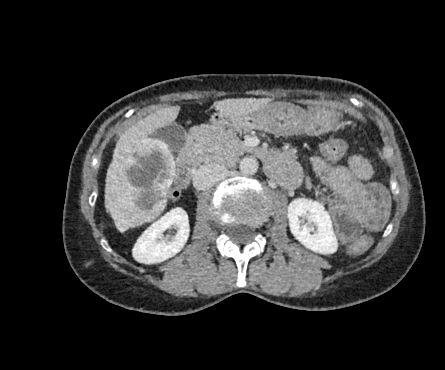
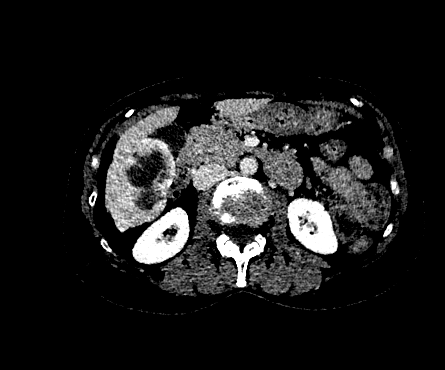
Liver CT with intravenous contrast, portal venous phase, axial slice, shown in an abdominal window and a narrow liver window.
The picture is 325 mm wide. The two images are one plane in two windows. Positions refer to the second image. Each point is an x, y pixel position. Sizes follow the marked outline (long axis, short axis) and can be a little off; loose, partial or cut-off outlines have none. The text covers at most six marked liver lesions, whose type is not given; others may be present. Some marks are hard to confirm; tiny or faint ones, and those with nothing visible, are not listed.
{"findings": "There is a hypoattenuating lesion in the right hepatic lobe, measuring about 56 by 34 mm.", "appearance": "Its attenuation is about 65 HU; the adjacent liver is about 120 HU. It is partially enhancing, ranging from about 20 to 135 HU. It is well defined.", "impression": "Hypoattenuating lesion, 5.6 cm, in the right hepatic lobe."}